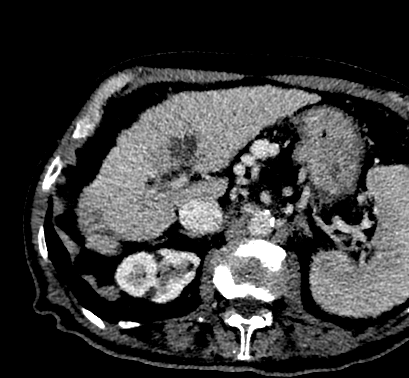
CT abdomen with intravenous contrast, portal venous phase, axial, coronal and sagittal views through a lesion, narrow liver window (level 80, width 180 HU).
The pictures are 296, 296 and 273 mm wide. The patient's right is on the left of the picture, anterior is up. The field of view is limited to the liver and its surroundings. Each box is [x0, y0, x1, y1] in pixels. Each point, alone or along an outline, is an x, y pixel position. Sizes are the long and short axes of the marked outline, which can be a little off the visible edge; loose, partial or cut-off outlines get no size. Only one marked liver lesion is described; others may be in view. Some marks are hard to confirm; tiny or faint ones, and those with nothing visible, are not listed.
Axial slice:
This slice shows a rounded poorly enhancing, hypoattenuating lesion in the liver, about 26 x 25 mm. It measures about 45 HU against about 95 HU in the liver around it. Location on the image: [167, 134, 197, 167].
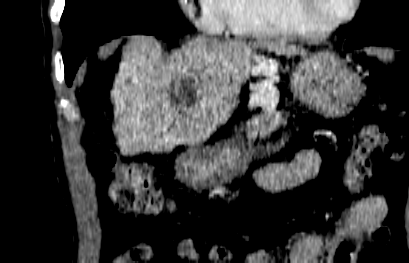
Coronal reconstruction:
Location on the image: (183, 91).
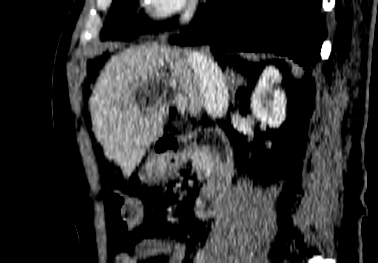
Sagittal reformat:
36 x 23 mm. Location on the image: [134, 69, 168, 113].
Summary: Rounded poorly enhancing, hypoattenuating lesion in the liver.